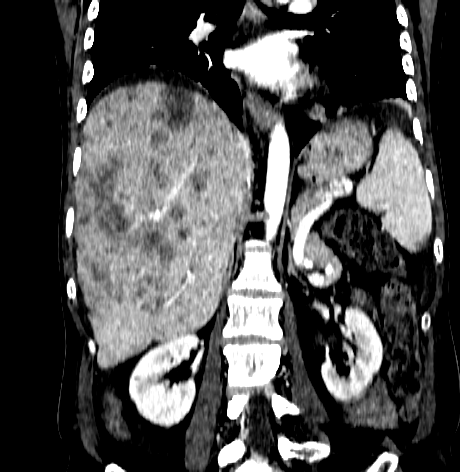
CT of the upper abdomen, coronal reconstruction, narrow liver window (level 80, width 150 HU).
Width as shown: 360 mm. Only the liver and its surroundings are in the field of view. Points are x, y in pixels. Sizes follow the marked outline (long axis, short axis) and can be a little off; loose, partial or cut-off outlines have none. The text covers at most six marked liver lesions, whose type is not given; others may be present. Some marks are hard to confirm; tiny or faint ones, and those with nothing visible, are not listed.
This plane shows seven marked areas, which belong to three liver lesions. (1a) Large hypoattenuating part, in the right lobe, at (110, 280). (1b) Hypoattenuating part, 40 x 33 mm, in the right liver lobe, at (176, 108). (2) Hypoattenuating lesion in the right hepatic lobe, 28 x 12 mm overall, at (178, 214). (3) 19 x 14 mm ovoid hypoattenuating focal lesion in the right lobe, at (196, 181). (1c) Hypoattenuating part, in the right lobe, at (159, 178). (1d) Hypoattenuating part, 15 x 12 mm, in the right lobe, at (158, 138). Part 1a is hypoattenuating to the liver parenchyma by about 20 HU (80 versus 100 HU). It is heterogeneous, ranging from about 55 to 105 HU. Its outline is notched, as when neighboring lesions touch.